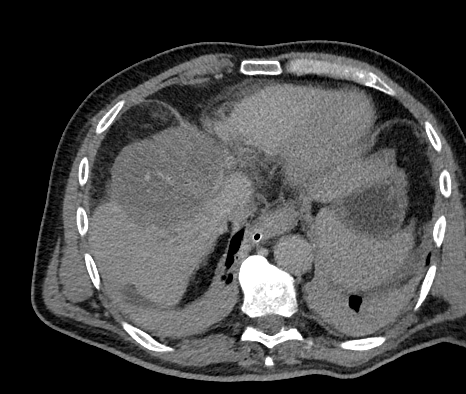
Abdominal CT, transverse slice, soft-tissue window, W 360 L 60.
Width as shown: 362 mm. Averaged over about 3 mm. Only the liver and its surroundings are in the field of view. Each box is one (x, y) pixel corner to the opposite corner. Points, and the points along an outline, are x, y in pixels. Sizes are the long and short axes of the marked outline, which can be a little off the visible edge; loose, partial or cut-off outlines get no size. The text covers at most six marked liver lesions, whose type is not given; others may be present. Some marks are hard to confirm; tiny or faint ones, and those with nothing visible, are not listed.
On this image: Hypoattenuating lesion mostly in the right hepatic lobe, about 90 by 70 mm. It measures about 40 HU against about 65 HU in the liver around it. Position: (111, 129) to (221, 228).
Conclusion: Hypoattenuating lesion mostly in the right hepatic lobe, up to 9.0 cm here.